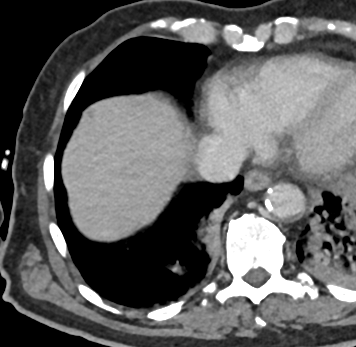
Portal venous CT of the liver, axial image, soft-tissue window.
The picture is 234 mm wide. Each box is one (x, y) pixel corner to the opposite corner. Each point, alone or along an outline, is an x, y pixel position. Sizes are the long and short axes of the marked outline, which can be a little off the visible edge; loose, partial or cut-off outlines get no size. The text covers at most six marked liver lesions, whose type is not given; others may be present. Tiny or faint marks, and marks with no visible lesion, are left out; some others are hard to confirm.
FINDINGS: A hypoattenuating lesion is seen in the right liver lobe, toward the front. Position: (89, 114).
Conclusion: Hypoattenuating lesion in the right liver lobe.